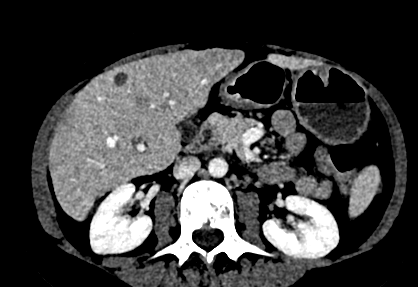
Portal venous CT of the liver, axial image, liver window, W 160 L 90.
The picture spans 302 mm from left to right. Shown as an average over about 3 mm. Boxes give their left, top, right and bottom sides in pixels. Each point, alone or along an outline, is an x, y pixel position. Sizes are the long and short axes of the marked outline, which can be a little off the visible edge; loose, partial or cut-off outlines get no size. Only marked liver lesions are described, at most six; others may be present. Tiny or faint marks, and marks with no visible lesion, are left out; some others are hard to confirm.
{"findings": "Rounded poorly enhancing, hypoattenuating lesion in the liver, about 1.0 x 1.0 cm.", "appearance": "It measures about 50 HU against about 105 HU in the liver around it.", "position": "left=114, top=72, right=127, bottom=85.", "impression": "Rounded poorly enhancing, hypoattenuating lesion, 1.0 cm, in the liver."}